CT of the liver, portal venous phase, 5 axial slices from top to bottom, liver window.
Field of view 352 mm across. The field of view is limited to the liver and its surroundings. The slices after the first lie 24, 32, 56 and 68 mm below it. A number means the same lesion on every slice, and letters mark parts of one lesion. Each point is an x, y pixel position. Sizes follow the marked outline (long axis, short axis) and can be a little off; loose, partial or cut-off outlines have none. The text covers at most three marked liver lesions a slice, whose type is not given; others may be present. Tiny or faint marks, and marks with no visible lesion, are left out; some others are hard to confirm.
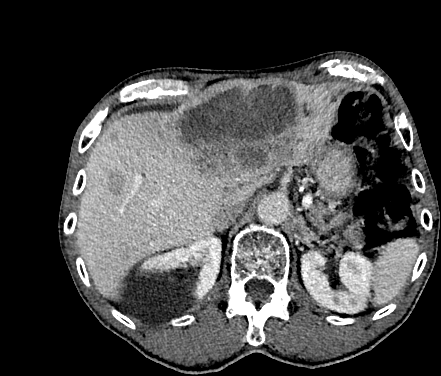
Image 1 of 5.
This slice shows at least three marked liver lesions. (1) 100 by 71 mm poorly enhancing, hypoattenuating lesion mainly in the left lobe, at (234, 131). (2) 19 by 14 mm oval hypoattenuating focal lesion in the right liver lobe, at (116, 182). (3) Hypoattenuating focal lesion, in the left hepatic lobe, at (316, 153). It is larger on the slices above. Lesion 1's attenuation is about 45 HU; the adjacent liver is about 85 HU.
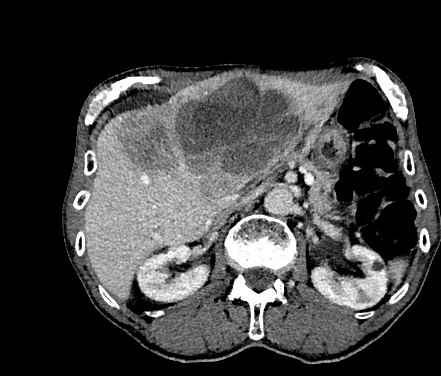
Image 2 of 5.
(1) A lobulated poorly enhancing, hypoattenuating lesion is seen in the liver; it measures about 150 by 91 mm overall on this slice. It is hypoattenuating to the liver parenchyma by about 40 HU (50 versus 90 HU). It could be a cluster of lesions or two adjacent lesions that have merged.
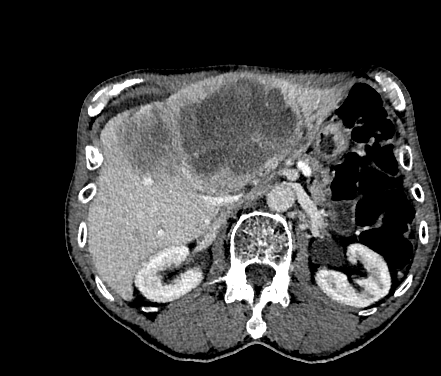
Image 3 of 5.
(1) There is a large hypoattenuating, poorly enhancing mass in the liver. Its attenuation is about 50 HU; the adjacent liver is about 90 HU. It may consist of adjoining lesions. Position: (233, 132).
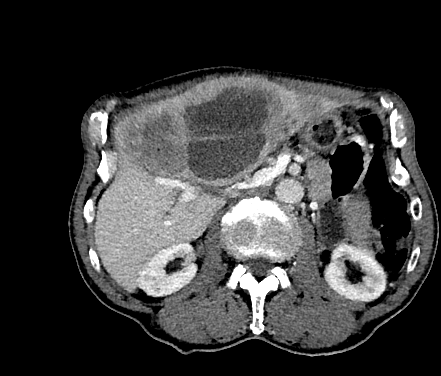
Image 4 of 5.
(1) There is a poorly enhancing, hypoattenuating lesion in the liver, measuring about 127 by 65 mm. It is hypoattenuating to the liver parenchyma by about 40 HU (40 versus 80 HU).
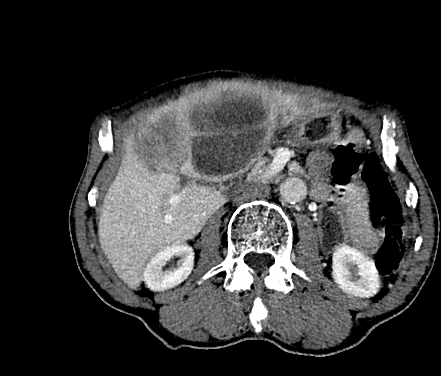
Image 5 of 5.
(1) This slice shows a poorly enhancing, hypoattenuating mass lesion in the liver, about 113 by 64 mm. It measures about 45 HU against about 85 HU in the liver around it.
Impression: These slices show three marked liver lesions in both lobes.